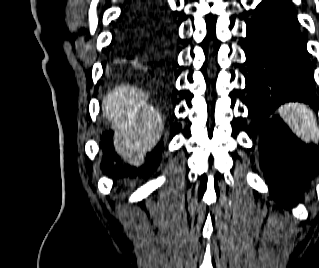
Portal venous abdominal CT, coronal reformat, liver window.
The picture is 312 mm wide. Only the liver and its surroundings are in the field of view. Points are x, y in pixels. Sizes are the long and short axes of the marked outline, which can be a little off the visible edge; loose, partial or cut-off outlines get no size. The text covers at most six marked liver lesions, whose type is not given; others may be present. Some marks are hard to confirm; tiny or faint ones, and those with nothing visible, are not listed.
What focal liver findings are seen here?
This plane shows a focal lesion in the right hepatic lobe.
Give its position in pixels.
Position: (129, 158).